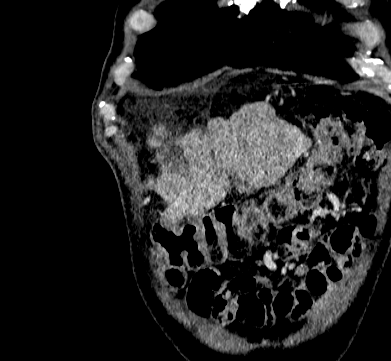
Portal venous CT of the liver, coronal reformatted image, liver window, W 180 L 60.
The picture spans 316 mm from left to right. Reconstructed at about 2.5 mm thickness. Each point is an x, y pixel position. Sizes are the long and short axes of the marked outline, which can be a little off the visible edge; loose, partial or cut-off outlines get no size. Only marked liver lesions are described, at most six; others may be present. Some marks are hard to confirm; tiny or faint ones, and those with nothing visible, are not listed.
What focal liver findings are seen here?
This plane shows a large lesion mostly in the left hepatic lobe.
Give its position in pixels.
It lies at (255, 131).